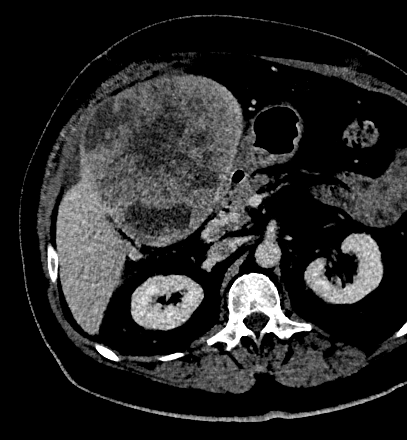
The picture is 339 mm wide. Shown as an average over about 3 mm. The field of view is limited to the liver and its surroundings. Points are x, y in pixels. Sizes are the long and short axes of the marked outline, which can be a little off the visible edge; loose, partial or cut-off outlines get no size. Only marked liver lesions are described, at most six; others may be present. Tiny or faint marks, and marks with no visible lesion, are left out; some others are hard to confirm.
CT abdomen, portal venous phase, transverse slice, liver window, W 200 L 90.
FINDINGS: There is a hypoattenuating mass in the liver, abutting the liver capsule, measuring about 148 x 122 mm. Its attenuation is about 55 HU; the adjacent liver is about 100 HU. It is partially enhancing, ranging from about 20 to 85 HU.
Impression: Hypoattenuating mass in the liver, up to 14.8 cm here.